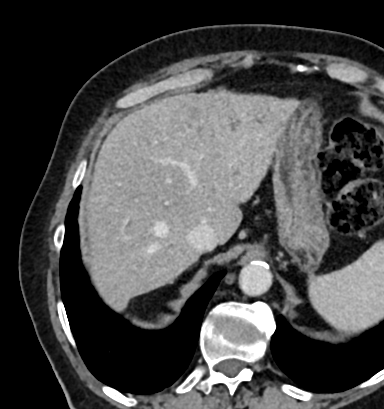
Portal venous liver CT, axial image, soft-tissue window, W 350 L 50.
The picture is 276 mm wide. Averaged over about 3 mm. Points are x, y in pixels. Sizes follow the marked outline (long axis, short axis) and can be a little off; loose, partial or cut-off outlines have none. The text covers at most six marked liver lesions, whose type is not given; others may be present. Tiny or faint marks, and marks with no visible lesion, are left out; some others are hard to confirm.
A hypoattenuating lesion is seen in the left liver lobe. It is larger on the slices below. It lies at (194, 112).